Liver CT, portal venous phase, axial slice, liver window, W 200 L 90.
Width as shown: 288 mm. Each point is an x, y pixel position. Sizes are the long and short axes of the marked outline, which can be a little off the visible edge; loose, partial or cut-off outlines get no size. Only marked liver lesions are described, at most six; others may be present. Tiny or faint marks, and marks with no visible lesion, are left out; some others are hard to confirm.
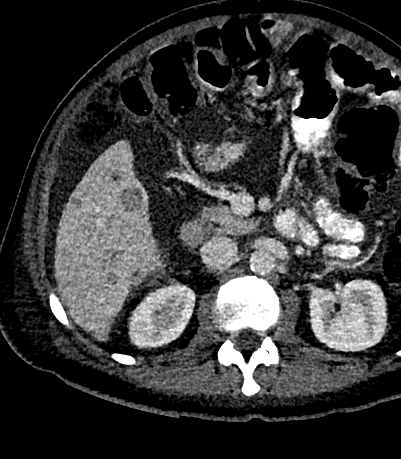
FINDINGS: At least three marked liver lesions are seen on this slice. (1) 18 x 18 mm hypoattenuating lesion in the right liver lobe, at (131, 199). (2) Hypoattenuating lesion, 7 x 5 mm, in the right hepatic lobe, at (75, 201). (3) 6 mm hypoattenuating focal lesion in the right lobe, at (115, 177). At this size, lesions 2 and 3 are too small to characterize. Lesion 1's attenuation is about 75 HU; the adjacent liver is about 105 HU.
Impression: Multiple liver lesions in the right lobe, up to 1.8 cm here. All are hypoattenuating to the liver.